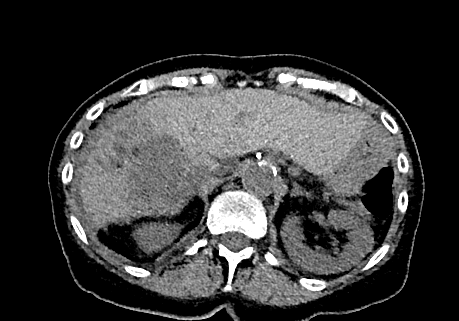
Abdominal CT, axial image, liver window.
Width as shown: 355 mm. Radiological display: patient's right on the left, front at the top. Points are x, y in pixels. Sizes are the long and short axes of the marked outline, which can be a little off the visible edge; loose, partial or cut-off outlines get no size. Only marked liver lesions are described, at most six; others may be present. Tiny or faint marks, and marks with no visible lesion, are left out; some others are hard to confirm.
On this image: Large lesion mainly in the right lobe. It lies at (154, 165).
Summary: Large lesion mainly in the right lobe.